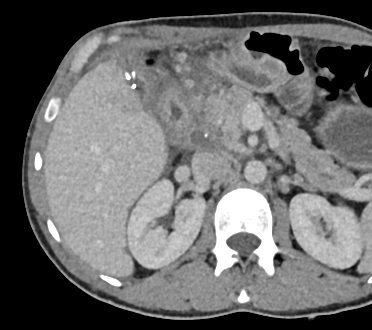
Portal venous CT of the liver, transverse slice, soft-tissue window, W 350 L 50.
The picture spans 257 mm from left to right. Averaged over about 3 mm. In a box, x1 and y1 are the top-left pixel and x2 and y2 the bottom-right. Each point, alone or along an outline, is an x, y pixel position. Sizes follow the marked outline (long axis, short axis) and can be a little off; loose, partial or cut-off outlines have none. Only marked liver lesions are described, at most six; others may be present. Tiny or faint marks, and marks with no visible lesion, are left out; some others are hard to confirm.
{"findings": "Hypoattenuating lesion in the right liver lobe, toward the front.", "appearance": "It is hypoattenuating to the liver parenchyma by about 20 HU (85 versus 105 HU).", "position": "(131, 105).", "impression": "Hypoattenuating lesion in the right liver lobe on this slice."}